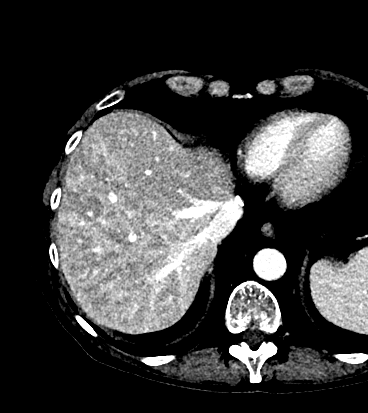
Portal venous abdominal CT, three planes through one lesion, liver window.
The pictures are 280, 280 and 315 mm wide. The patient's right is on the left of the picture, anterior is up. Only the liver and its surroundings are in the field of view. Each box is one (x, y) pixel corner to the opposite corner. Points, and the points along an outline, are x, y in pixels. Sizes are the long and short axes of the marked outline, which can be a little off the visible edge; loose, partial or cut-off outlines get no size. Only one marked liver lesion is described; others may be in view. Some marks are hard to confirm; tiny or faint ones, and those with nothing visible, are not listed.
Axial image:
This slice shows a hypoattenuating lesion in the right hepatic lobe. It is hypoattenuating to the liver parenchyma by about 20 HU (105 versus 125 HU). Position: (89, 207).
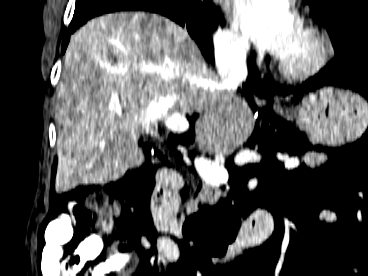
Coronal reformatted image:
Location on the image: (90, 82).
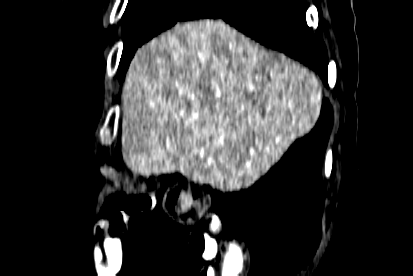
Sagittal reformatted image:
It lies at (208, 79).
IMPRESSION: Hypoattenuating lesion in the right hepatic lobe.